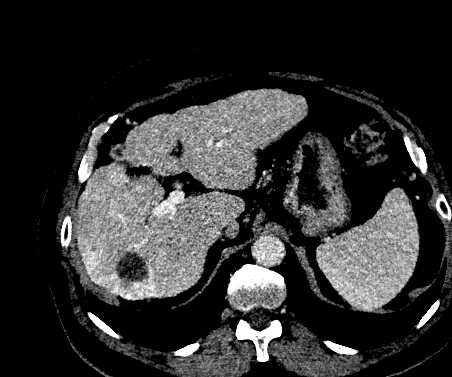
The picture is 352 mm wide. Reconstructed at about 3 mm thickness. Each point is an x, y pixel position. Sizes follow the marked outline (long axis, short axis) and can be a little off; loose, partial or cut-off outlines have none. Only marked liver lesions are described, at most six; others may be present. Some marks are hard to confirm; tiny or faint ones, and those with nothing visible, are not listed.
CT of the upper abdomen, portal venous phase, axial image, liver window.
Findings: There is a hypoattenuating lesion in the right hepatic lobe, toward the back, measuring about 25 x 24 mm. It is hypoattenuating to the liver parenchyma by about 85 HU (25 versus 110 HU). It is well circumscribed.
Summary: Hypoattenuating lesion, 2.5 cm, in the right hepatic lobe.